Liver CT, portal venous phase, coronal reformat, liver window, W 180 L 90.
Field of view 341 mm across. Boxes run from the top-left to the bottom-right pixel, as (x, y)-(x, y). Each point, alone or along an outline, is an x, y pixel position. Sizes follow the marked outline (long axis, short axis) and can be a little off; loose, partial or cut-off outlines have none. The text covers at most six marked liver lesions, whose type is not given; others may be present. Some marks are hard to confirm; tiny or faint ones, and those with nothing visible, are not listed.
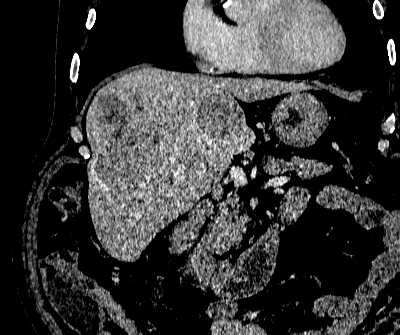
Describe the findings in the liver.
This plane shows two marked liver lesions. (1) Large lobulated slightly hypoattenuating mass in the right hepatic lobe, at (131, 153). (2) 4.0 x 3.9 cm hypoattenuating mass lesion in the left lobe, outline (222, 92) (229, 94) (239, 107) (242, 113) (242, 122) (237, 131) (233, 132) (226, 138) (216, 138) (215, 136) (208, 134) (200, 126) (198, 121) (198, 109) (201, 102) (207, 96) (213, 93).
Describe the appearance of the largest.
Lesion 1's attenuation is about 80 HU; the adjacent liver is about 95 HU. It may consist of adjoining lesions.